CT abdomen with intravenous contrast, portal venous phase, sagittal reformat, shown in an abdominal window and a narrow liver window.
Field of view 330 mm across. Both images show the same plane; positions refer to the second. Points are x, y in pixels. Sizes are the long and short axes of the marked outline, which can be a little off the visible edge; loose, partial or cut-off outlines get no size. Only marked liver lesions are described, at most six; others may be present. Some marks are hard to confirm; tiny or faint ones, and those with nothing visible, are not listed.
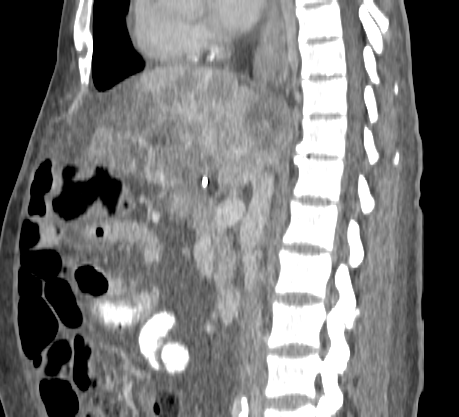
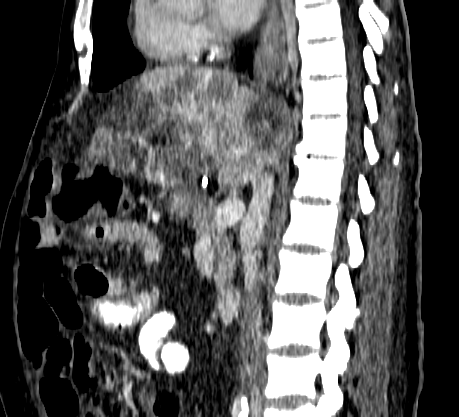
This plane shows two marked areas that join into one lesion outside it. (1a) Large hypoattenuating part, in the left liver lobe, at (127, 111). (1b) Lobulated hypoattenuating part in the liver, 48 x 31 mm overall, at (265, 124). Part 1a measures about 65 HU against about 105 HU in the liver around it. It is partially enhancing, ranging from about 25 to 100 HU. It could be a cluster of lesions or two adjacent lesions that have merged.